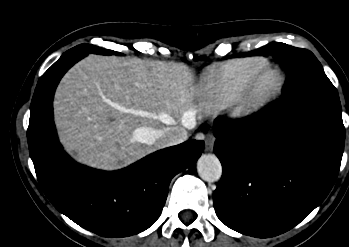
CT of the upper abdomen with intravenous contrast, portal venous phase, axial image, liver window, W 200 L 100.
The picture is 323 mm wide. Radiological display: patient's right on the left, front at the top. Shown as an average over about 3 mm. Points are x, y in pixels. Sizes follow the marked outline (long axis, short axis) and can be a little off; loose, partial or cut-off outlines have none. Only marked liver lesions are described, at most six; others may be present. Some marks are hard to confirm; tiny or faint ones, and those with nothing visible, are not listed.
On this image: Two marked liver lesions are seen on this slice. (1) Hypoattenuating lesion, 6 mm, in the right hepatic lobe, subcapsular, at (74, 152). (2) Hypoattenuating lesion, 7 by 5 mm, in the right hepatic lobe, at (110, 119). Both are too small to characterize.
Conclusion: Two liver lesions in the right lobe, the largest 7 mm on this slice.